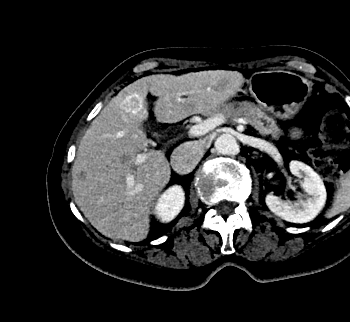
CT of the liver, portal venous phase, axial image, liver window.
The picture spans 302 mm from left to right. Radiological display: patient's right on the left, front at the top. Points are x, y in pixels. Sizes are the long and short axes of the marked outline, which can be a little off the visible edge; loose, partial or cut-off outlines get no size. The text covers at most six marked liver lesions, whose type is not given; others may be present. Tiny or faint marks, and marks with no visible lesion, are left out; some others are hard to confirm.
On this image: Three marked liver lesions are seen on this slice. (1) 1.4 x 1.1 cm slightly hypoattenuating focal lesion in the left hepatic lobe, at (221, 84). (2) Faintly hyperattenuating lesion in the right liver lobe, toward the front, at (133, 103). (3) 0.8 cm hypoattenuating focal lesion in the right hepatic lobe, at (81, 175). Lesion 3 is too small to characterize. Lesion 1's attenuation is about 105 HU; the adjacent liver is about 120 HU.
Conclusion: Three liver lesions in both lobes on this slice.